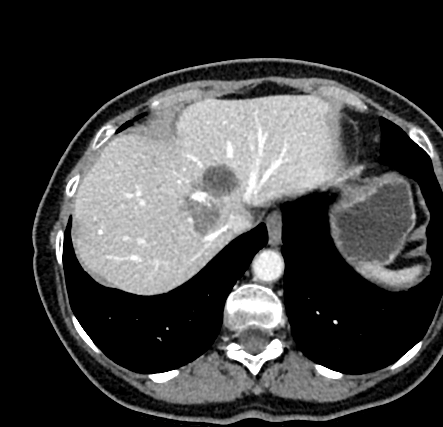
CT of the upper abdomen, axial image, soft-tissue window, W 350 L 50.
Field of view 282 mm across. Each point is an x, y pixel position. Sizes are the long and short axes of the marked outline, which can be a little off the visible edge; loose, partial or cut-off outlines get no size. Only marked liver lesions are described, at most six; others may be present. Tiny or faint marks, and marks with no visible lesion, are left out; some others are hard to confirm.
- Findings: This slice shows two marked areas that join into one lesion outside it. (1a) 22 by 20 mm hypoattenuating part in the liver, at (217, 181). (1b) 23 by 21 mm hypoattenuating part in the liver, at (206, 215).
- Appearance: Part 1a's attenuation is about 25 HU; the adjacent liver is about 140 HU.